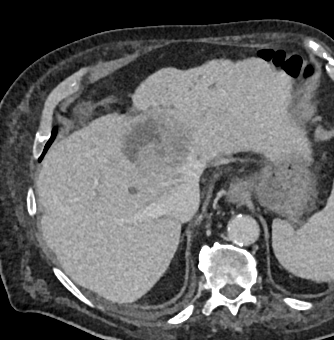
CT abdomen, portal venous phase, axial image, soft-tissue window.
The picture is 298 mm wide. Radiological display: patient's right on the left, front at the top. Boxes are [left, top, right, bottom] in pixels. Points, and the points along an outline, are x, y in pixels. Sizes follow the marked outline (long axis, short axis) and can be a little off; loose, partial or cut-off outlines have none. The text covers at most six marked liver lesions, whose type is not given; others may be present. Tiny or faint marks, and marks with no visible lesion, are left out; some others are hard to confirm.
On this image: This slice shows two marked liver lesions. (1) 68 x 57 mm hypoattenuating lesion in the liver, outline 162,107 166,108 169,112 173,114 179,120 185,122 192,127 194,129 194,134 192,145 185,161 169,175 152,178 144,175 140,169 124,155 122,152 122,138 130,125 147,116 155,114. (2) Hypoattenuating lesion, in the right liver lobe, at (132, 190). It is larger on the slices below. Lesion 1 is hypoattenuating to the liver parenchyma by about 35 HU (65 versus 100 HU). It is partially enhancing, ranging from about 20 to 90 HU.
Impression: Two liver lesions, the largest 6.8 cm on this slice.